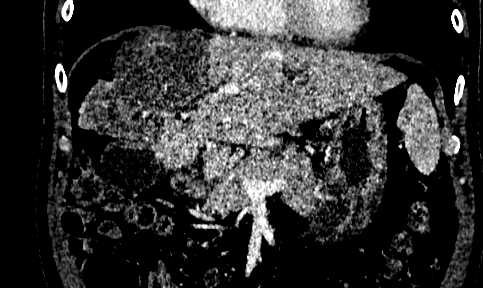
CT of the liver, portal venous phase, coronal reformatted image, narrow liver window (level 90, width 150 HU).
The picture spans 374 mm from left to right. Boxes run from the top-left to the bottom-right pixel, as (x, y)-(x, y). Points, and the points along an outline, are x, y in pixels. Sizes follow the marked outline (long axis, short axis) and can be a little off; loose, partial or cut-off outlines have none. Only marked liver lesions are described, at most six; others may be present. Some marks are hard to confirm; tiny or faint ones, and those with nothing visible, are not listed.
FINDINGS: Two focal liver lesions are marked on this plane. (1) Large hypoattenuating, poorly enhancing lesion mainly in the right lobe, subcapsular, at (162, 74). (2) Hypoattenuating lesion, in the left liver lobe, at (293, 69). Lesion 1's attenuation is about 50 HU; the adjacent liver is about 95 HU. Its outline is notched, as when neighboring lesions touch.
Summary: Two liver lesions in both lobes on this plane.